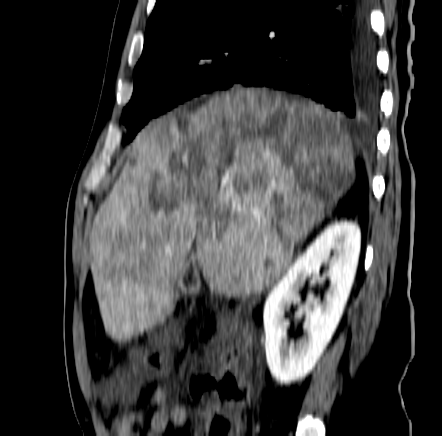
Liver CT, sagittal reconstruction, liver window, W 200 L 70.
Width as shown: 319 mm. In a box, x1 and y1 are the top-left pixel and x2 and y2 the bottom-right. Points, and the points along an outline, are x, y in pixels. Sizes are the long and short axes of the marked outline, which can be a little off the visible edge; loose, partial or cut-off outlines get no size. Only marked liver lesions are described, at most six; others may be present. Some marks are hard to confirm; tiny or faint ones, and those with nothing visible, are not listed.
Description: This plane shows five marked areas, which belong to three liver lesions. (1a) Large hypoattenuating part mostly in the right hepatic lobe, at (193, 177). (1b) Hypoattenuating part in the right lobe, at (243, 182). (2) 9 by 6 mm hypoattenuating lesion in the right hepatic lobe, outline 265,259 271,259 271,262 273,263 271,269 266,269 266,266 264,265. (1c) Hypoattenuating part, in the right hepatic lobe, at (226, 219). (3) Hypoattenuating lesion in the liver, at (131, 160). At this size, lesion 2 is too small to characterize. Part 1a is hypoattenuating to the liver parenchyma by about 25 HU (50 versus 75 HU). It could be a cluster of lesions or two adjacent lesions that have merged.
Conclusion: Multiple liver lesions. All are hypoattenuating to the liver.